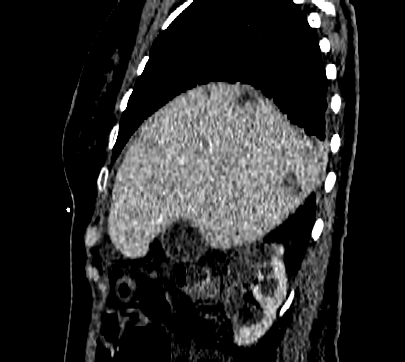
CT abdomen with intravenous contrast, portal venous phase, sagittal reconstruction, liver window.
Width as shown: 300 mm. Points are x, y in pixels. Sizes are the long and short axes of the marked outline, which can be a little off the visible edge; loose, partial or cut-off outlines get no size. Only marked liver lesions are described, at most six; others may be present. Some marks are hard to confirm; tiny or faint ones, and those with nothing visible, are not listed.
On this image: This plane shows three marked liver lesions. (1) Hypoattenuating, poorly enhancing lesion, 17 by 14 mm, in the right liver lobe, abutting the liver capsule, at (248, 98). (2) 18 by 11 mm hypoattenuating, poorly enhancing lesion in the right liver lobe, posteriorly, at (290, 181). (3) Hypoattenuating focal lesion, 6 mm, in the right liver lobe, at (206, 91). Lesion 3 is too small to characterize. Lesion 1 measures about 40 HU against about 90 HU in the liver around it.
Conclusion: Three liver lesions in the right lobe, the largest 1.8 cm on this plane. All are hypoattenuating to the liver.